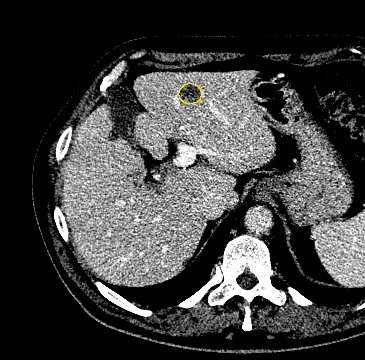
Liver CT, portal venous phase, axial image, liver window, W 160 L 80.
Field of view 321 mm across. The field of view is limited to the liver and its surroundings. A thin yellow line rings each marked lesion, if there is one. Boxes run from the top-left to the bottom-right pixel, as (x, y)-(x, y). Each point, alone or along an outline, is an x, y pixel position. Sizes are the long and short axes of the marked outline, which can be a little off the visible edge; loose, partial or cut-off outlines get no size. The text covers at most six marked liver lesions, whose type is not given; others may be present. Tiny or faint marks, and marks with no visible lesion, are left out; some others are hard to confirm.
FINDINGS: Rounded hypoattenuating, poorly enhancing lesion in the left hepatic lobe, about 1.9 x 1.7 cm. It is hypoattenuating to the liver parenchyma by about 65 HU (35 versus 100 HU).
IMPRESSION: Rounded hypoattenuating, poorly enhancing lesion, 1.9 cm, in the left hepatic lobe.